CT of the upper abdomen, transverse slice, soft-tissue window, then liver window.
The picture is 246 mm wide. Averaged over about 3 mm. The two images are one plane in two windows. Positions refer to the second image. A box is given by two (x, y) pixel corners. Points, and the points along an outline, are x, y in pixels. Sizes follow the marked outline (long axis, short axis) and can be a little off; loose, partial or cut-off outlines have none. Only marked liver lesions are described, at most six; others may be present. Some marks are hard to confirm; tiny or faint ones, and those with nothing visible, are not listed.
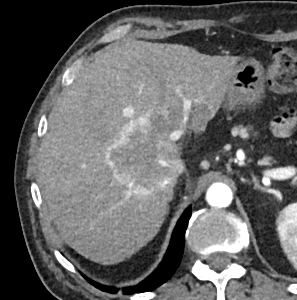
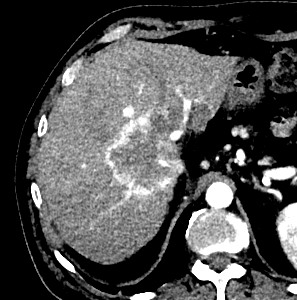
Findings: One marked liver lesion appears as two separate parts on this slice. (1a) Large part in the liver, at (141, 155). (1b) 2.6 x 1.6 cm ovoid hypoattenuating part mainly in the left lobe, abutting the liver capsule, outline (201, 105) (205, 105) (209, 109) (211, 113) (210, 117) (200, 130) (198, 131) (186, 130) (186, 125) (189, 120) (189, 116) (191, 112). Part 1a could be a cluster of lesions or two adjacent lesions that have merged.